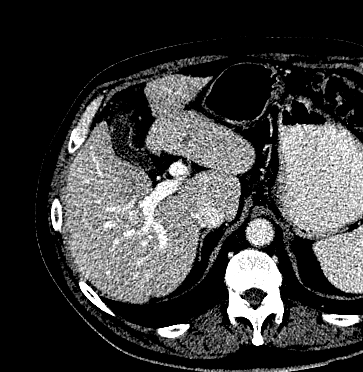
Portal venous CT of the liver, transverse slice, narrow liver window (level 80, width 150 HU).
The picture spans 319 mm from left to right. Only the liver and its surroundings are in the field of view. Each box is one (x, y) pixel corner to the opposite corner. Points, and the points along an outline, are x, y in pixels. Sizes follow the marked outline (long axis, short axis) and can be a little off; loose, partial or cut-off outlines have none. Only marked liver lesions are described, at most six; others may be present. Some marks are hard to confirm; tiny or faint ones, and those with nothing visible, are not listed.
Description: This slice shows a hypoattenuating lesion in the liver, about 5 mm. It is too small to characterize. Location on the image: (184, 138) to (188, 141).
IMPRESSION: Hypoattenuating lesion in the liver, up to 5 mm here.